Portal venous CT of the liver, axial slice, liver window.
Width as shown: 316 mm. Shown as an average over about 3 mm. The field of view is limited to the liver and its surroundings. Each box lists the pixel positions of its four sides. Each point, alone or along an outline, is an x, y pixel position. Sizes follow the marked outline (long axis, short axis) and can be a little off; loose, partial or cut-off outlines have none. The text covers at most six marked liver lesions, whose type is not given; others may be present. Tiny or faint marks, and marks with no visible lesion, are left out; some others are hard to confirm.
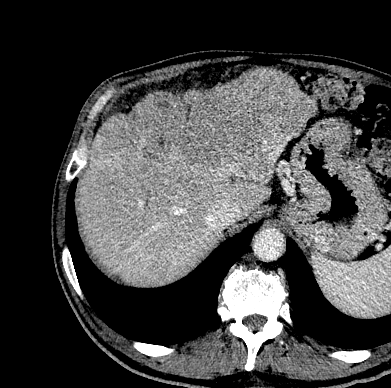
Description: A large lobulated almost isoattenuating mass is seen mainly in the left lobe. It measures about 70 HU against about 75 HU in the liver around it. It could be a cluster of lesions or two adjacent lesions that have merged. Position: (247, 119).
Conclusion: Large lobulated almost isoattenuating mass mainly in the left lobe.